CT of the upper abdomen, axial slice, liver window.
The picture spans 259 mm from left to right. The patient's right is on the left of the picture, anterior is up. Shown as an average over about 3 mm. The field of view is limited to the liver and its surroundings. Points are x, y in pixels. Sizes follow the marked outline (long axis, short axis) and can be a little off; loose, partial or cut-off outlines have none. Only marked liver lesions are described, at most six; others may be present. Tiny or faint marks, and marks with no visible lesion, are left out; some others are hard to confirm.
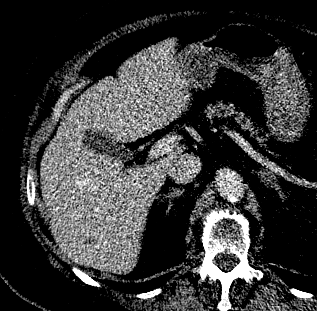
{"findings": "This slice shows a hypoattenuating lesion in the right liver lobe, toward the back, about 12 x 9 mm.", "appearance": "Its attenuation is about 60 HU; the adjacent liver is about 90 HU.", "position": "(87, 239).", "impression": "Hypoattenuating lesion in the right liver lobe, up to 1.2 cm here."}